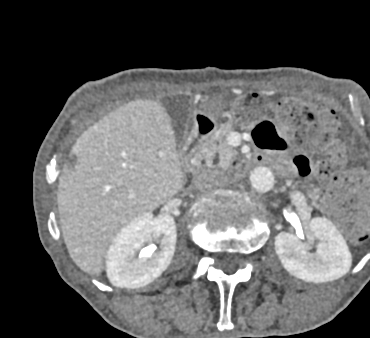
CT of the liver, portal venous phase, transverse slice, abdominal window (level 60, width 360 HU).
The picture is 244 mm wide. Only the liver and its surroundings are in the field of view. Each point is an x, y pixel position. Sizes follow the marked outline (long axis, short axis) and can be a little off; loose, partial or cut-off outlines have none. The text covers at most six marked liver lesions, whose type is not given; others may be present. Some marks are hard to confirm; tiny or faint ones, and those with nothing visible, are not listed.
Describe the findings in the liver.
There is a hypoattenuating focal lesion in the right hepatic lobe, measuring about 9 x 6 mm. At this size it is too small to characterize.
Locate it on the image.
It lies at (71, 161).